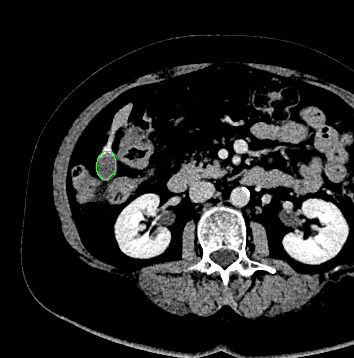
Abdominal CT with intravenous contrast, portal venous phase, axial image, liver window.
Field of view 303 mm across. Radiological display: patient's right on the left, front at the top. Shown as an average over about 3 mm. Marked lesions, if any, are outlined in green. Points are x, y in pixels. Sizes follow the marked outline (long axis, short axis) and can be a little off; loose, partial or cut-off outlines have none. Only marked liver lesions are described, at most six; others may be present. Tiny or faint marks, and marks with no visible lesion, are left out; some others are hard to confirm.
There is an oval focal lesion in the right lobe, measuring about 24 by 16 mm.